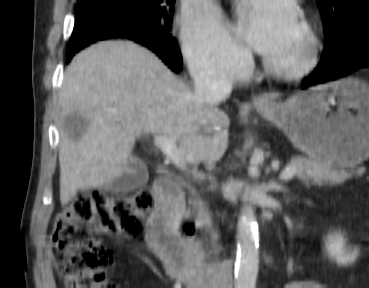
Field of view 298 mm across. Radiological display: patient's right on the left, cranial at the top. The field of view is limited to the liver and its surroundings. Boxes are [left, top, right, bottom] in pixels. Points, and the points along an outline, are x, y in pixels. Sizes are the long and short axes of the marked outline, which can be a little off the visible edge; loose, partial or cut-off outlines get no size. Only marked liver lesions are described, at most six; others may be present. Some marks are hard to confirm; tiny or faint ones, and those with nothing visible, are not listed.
CT of the liver, portal venous phase, coronal reformatted image, soft-tissue window, W 400 L 40.
FINDINGS: There is a hypoattenuating lesion in the right lobe, measuring about 28 x 22 mm. It is hypoattenuating to the liver parenchyma by about 55 HU (30 versus 85 HU). Outline: 71,108 81,108 82,111 85,111 86,116 89,117 90,121 88,129 86,130 84,135 82,135 81,138 78,139 78,141 73,141 72,138 69,138 68,135 65,135 61,126 63,117 65,116 67,111 71,110.
Conclusion: Hypoattenuating lesion in the right lobe, 2.8 cm on this plane.